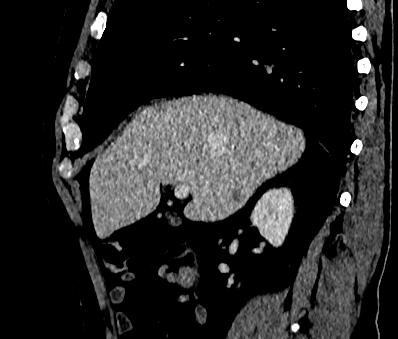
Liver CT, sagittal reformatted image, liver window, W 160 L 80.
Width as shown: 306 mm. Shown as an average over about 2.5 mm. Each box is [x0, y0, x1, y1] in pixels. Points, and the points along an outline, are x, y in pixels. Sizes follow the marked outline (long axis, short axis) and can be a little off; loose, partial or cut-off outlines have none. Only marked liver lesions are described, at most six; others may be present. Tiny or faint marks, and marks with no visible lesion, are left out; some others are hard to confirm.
Findings: This plane shows a hypoattenuating focal lesion in the right hepatic lobe, about 10 by 8 mm. It measures about 55 HU against about 90 HU in the liver around it. Position: [232, 191, 241, 202].
Summary: Hypoattenuating focal lesion in the right hepatic lobe, 1.0 cm on this plane.